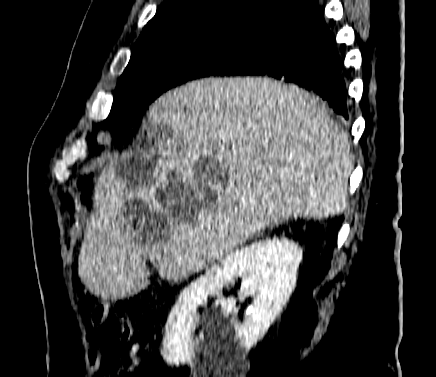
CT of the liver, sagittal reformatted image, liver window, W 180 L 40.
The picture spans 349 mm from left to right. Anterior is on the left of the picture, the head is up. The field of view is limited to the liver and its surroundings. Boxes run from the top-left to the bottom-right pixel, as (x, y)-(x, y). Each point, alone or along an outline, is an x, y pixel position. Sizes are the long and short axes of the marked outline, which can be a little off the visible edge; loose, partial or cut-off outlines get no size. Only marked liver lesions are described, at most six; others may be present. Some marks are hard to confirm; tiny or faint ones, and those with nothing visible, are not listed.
{"findings": "There is a large hypoattenuating lesion in the right liver lobe.", "appearance": "Its attenuation is about 25 HU; the adjacent liver is about 60 HU. Its outline is notched, as when neighboring lesions touch.", "position": "(181, 198).", "impression": "Large hypoattenuating lesion in the right liver lobe on this plane."}